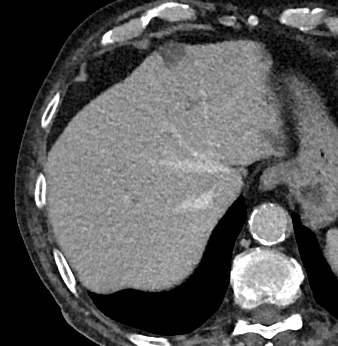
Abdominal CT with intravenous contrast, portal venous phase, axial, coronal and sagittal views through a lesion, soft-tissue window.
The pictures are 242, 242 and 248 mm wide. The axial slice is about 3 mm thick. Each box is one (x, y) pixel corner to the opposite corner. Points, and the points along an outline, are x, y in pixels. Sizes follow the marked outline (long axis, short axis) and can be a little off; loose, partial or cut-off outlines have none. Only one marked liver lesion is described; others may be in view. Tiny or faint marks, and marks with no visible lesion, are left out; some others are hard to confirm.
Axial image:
This slice shows a round hypoattenuating focal lesion in the liver, about 21 x 19 mm. It measures about 10 HU against about 80 HU in the liver around it. Its margin is well defined. Its edge follows 165,43 182,43 184,46 185,55 173,69 169,69 162,64 162,56 158,53 158,47.
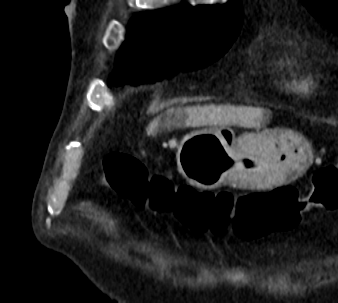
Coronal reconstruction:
25 x 14 mm. Its edge follows 170,110 184,110 187,113 185,125 173,126 171,129 156,129 160,116 162,116 163,113 169,112.
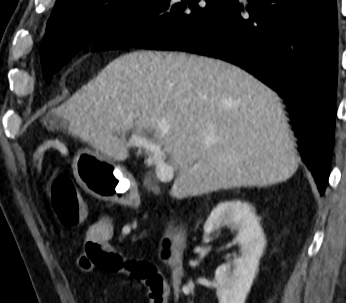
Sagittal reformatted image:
19 x 14 mm. Its outline runs through 50,110 58,113 58,115 63,117 65,120 69,120 69,123 65,129 51,129 50,126 45,125 44,121.
Conclusion: The lesion spans 24 mm transverse, 19 mm anteroposterior and 14 mm craniocaudal, volume about 2.6 mL.